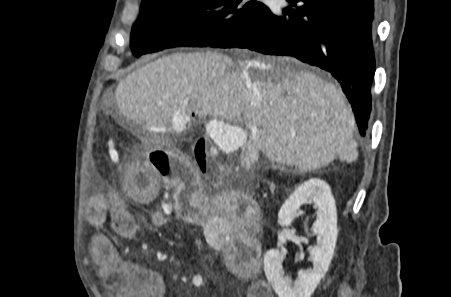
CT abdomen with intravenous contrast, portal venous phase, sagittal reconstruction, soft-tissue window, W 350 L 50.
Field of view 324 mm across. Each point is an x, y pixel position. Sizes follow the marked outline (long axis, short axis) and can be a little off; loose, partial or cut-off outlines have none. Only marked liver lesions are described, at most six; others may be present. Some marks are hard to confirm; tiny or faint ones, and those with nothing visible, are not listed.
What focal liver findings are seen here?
There is a hypoattenuating, poorly enhancing focal lesion in the right lobe.
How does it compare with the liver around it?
Its attenuation is about 45 HU; the adjacent liver is about 85 HU.
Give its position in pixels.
Position: (277, 75).